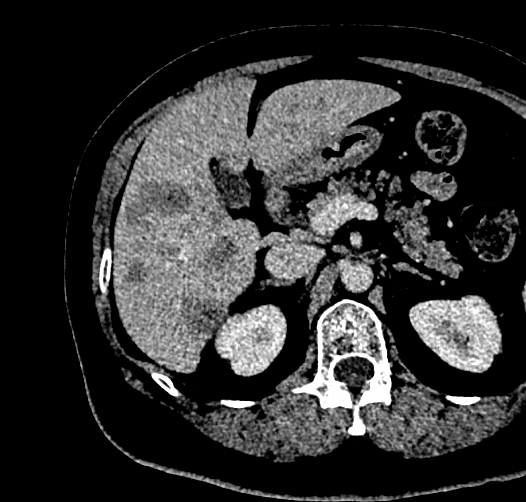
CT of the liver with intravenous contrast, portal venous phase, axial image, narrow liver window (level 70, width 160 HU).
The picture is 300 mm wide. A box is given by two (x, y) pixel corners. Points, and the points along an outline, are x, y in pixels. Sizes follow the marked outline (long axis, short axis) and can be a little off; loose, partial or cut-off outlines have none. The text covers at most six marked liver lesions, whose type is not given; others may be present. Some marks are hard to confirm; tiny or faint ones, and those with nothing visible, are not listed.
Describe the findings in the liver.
This slice shows at least five marked areas, which belong to at least four liver lesions. (1a) Lobulated hypoattenuating part in the right lobe, at (168, 199). (2) Rounded hypoattenuating, poorly enhancing lesion, 26 by 24 mm, in the right hepatic lobe, within (181, 298)-(222, 337). (1b) 23 by 16 mm oval hypoattenuating part in the right liver lobe, within (203, 236)-(237, 271). (3) 16 by 14 mm hypoattenuating lesion in the right hepatic lobe, within (121, 260)-(148, 284). (4) Oval hypoattenuating focal lesion in the right hepatic lobe, at (167, 250). This slice passes near its lower end.
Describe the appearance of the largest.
Part 1a is hypoattenuating to the liver parenchyma by about 25 HU (55 versus 80 HU). It may consist of adjoining lesions.